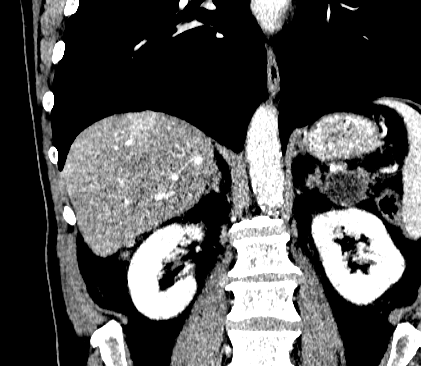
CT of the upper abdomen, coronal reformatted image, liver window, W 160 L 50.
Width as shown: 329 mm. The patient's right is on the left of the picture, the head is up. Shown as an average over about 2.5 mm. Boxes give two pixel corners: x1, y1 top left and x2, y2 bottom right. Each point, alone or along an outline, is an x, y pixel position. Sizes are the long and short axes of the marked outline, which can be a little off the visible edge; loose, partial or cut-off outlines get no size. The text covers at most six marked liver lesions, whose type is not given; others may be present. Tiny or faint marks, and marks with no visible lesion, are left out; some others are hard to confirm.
On this image: A hyperattenuating focal lesion is seen in the right liver lobe, subcapsular. It is hyperattenuating to the liver parenchyma by about 20 HU (95 versus 75 HU). Position: (144, 121).
IMPRESSION: Hyperattenuating focal lesion in the right liver lobe on this plane.